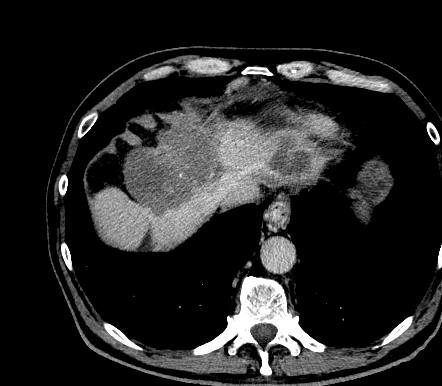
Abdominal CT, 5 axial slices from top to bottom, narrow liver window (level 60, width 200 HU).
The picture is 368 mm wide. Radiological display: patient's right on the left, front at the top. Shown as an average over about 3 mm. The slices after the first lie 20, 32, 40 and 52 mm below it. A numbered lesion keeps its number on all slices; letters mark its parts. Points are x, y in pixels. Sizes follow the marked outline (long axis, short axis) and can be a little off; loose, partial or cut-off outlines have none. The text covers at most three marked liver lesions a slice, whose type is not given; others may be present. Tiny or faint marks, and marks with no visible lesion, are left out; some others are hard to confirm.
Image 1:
One marked liver lesion appears as two separate parts on this slice. (1a) Large hypoattenuating part in the liver, at (159, 182). (1b) Round hypoattenuating part, 3.9 x 3.3 cm, in the left lobe, at (290, 160). Part 1a measures about 45 HU against about 80 HU in the liver around it.
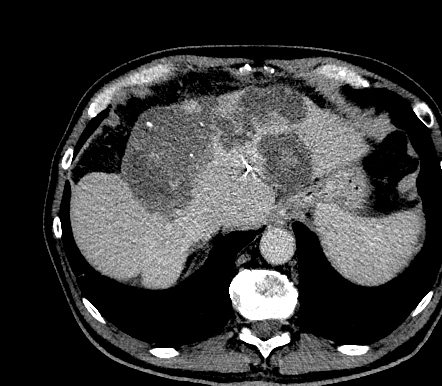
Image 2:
This slice shows two marked areas that join into one lesion outside it. (1a) Hypoattenuating part in the liver, 16.4 x 8.2 cm overall, at (168, 146). (1b) 5.5 x 4.6 cm hypoattenuating part in the left hepatic lobe, at (287, 163). Part 1a is hypoattenuating to the liver parenchyma by about 40 HU (40 versus 80 HU). It could be a cluster of lesions or two adjacent lesions that have merged.
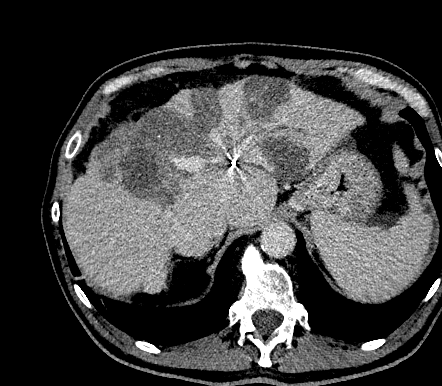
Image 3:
One marked liver lesion appears as five separate parts on this slice. (1a) Lobulated hypoattenuating part, 12.0 x 7.5 cm overall, mostly in the right hepatic lobe, at (138, 155). (1b) 4.5 x 3.6 cm hypoattenuating part in the left lobe, subcapsular, at (263, 95). (1c) Hypoattenuating part, 4.5 x 3.5 cm, in the left liver lobe, at (289, 160). Part 1a is hypoattenuating to the liver parenchyma by about 40 HU (40 versus 80 HU). It may consist of adjoining lesions.
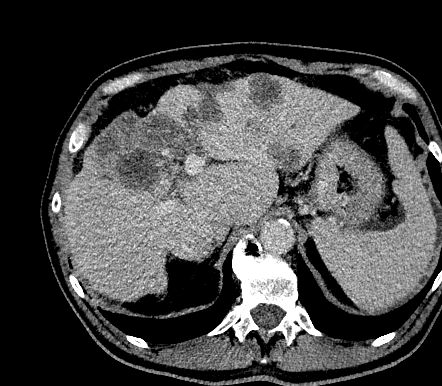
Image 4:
One marked liver lesion appears as three separate parts on this slice. (1a) Hypoattenuating part, 13.5 x 6.2 cm overall, mainly in the right lobe, at (131, 152). (1b) Hypoattenuating part, 3.2 x 2.8 cm, in the left hepatic lobe, subcapsular, at (265, 91). (1c) 3.0 x 2.0 cm oval hypoattenuating part in the left lobe, at (288, 157). Part 1a is hypoattenuating to the liver parenchyma by about 40 HU (40 versus 80 HU). It may consist of adjoining lesions.
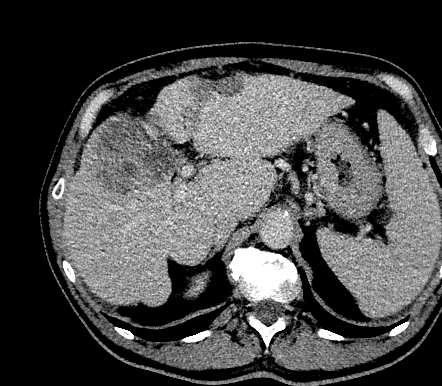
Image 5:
One marked liver lesion appears as two separate parts on this slice. (1a) 7.0 x 6.7 cm hypoattenuating part mainly in the right lobe, at (127, 149). (1b) Large hypoattenuating part mainly in the left lobe, subcapsular, at (202, 91). Part 1a's attenuation is about 45 HU; the adjacent liver is about 75 HU.
Summary: Marked liver lesions in both lobes; areas that are separate on one slice join above or below it.